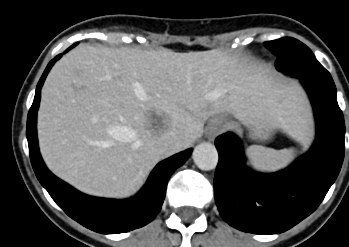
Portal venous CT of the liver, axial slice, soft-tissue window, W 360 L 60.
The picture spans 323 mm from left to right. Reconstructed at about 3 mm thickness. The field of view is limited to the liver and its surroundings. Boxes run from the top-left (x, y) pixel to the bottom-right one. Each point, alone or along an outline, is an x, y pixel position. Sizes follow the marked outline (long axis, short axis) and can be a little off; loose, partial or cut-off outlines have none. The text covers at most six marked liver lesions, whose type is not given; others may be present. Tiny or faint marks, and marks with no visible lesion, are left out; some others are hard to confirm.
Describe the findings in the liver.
At least three marked liver lesions are seen on this slice. (1) 28 by 26 mm hypoattenuating focal lesion in the liver, outline 151,108 154,108 167,113 171,120 170,128 158,137 152,137 144,127 144,113. (2) Hypoattenuating focal lesion, 9 mm, in the liver, outline 207,102 209,102 212,105 212,109 210,111 206,111 204,109 204,106. (3) Hypoattenuating lesion in the right lobe, at (82, 87).
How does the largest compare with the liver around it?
Lesion 1 is hypoattenuating to the liver parenchyma by about 40 HU (70 versus 110 HU).